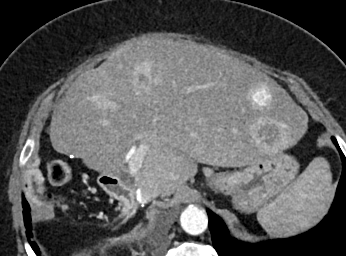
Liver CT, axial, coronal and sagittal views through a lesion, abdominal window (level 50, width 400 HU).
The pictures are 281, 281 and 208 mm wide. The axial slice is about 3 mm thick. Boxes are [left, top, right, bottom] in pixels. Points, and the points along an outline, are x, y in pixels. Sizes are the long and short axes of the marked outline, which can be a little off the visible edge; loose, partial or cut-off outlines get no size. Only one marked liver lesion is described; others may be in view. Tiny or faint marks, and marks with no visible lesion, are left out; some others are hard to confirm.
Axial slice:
A rounded hyperattenuating focal lesion is seen in the liver; it measures about 18 x 16 mm on this slice. Its attenuation is about 180 HU; the adjacent liver is about 65 HU. Its outline runs through 254,90 268,91 269,102 264,107 255,107 252,105 251,94.
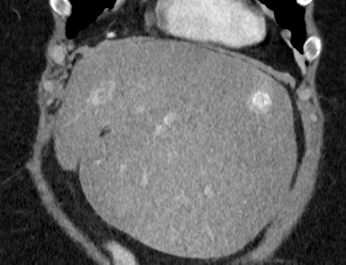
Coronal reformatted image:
18 x 15 mm. Its edge follows 257,90 267,91 266,93 269,103 267,104 265,109 256,109 252,105 253,104 252,98 254,95 253,93.
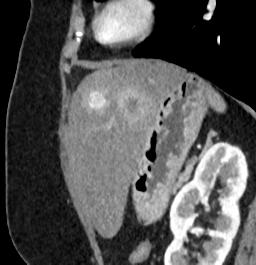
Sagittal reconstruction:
18 x 15 mm. Its edge follows 91,90 105,91 104,95 105,103 102,109 92,109 89,98.
IMPRESSION: The lesion spans 17 mm transverse, 17 mm anteroposterior and 16 mm craniocaudal, volume about 2.1 mL.